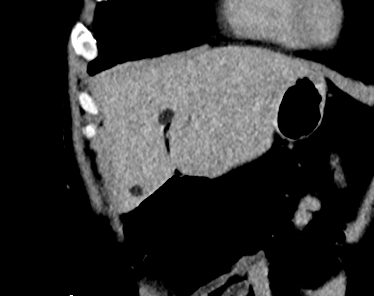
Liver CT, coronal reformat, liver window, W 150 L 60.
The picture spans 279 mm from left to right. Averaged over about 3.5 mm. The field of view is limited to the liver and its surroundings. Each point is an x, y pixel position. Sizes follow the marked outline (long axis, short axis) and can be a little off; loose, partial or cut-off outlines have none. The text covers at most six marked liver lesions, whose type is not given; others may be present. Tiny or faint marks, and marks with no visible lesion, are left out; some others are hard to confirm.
Two focal liver lesions are marked on this plane. (1) Hypoattenuating lesion, 14 x 10 mm, in the liver, at (166, 116). (2) 11 x 9 mm hypoattenuating lesion in the liver, at (136, 190). Lesion 1's attenuation is about 10 HU; the adjacent liver is about 75 HU. It is well defined.